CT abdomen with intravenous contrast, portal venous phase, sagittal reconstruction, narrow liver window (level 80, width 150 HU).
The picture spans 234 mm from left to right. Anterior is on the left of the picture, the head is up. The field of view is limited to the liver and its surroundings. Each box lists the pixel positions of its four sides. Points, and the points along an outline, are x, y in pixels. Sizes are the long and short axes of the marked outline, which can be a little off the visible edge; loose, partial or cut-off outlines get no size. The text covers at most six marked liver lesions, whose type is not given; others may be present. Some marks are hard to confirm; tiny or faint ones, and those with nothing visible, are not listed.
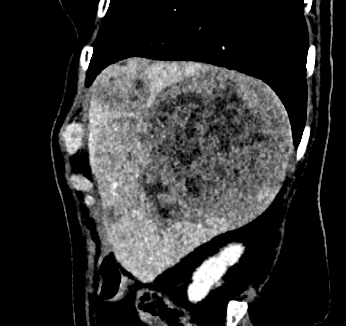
- Findings: One marked liver lesion appears as at least three separate parts on this plane. (1a) Large hypoattenuating part in the right liver lobe, at (210, 149). (1b) Round faintly hypoattenuating part, 3.2 x 2.8 cm, in the right liver lobe, within left=101, top=71, right=147, bottom=111. (1c) 1.3 x 1.1 cm rounded hypoattenuating part in the right liver lobe, toward the front, within left=104, top=205, right=120, bottom=223.
- Appearance: Part 1a's attenuation is about 55 HU; the adjacent liver is about 90 HU. It is partially enhancing, ranging from about 25 to 80 HU.